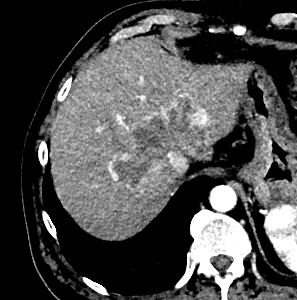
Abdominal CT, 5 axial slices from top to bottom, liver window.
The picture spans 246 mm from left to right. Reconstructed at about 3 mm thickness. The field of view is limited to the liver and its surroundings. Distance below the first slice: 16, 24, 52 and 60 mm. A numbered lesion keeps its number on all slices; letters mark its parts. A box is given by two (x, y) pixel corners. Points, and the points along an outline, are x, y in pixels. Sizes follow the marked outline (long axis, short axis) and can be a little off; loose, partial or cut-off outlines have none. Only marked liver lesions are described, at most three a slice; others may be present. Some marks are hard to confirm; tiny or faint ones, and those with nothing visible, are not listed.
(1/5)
(1) There is a large hypoattenuating lesion in the liver. It is hypoattenuating to the liver parenchyma by about 20 HU (55 versus 75 HU). Its outline is notched, as when neighboring lesions touch. It lies at (159, 136).
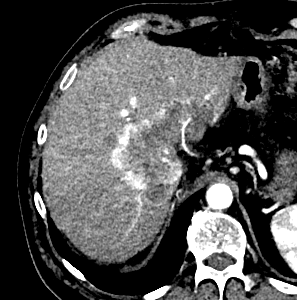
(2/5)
(1) There is a large hypoattenuating mass lesion in the liver. Its attenuation is about 60 HU; the adjacent liver is about 80 HU. Its attenuation is heterogeneous, from about 30 to 95 HU. Position: (180, 124).
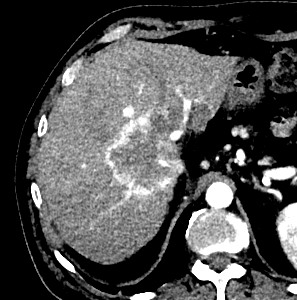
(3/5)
This slice shows two marked areas that join into one lesion outside it. (1a) Large part in the liver, at (141, 155). (1b) Ovoid hypoattenuating part, 26 by 16 mm, mostly in the left hepatic lobe, abutting the liver capsule, within (186, 105)-(211, 131). Part 1a could be a cluster of lesions or two adjacent lesions that have merged.
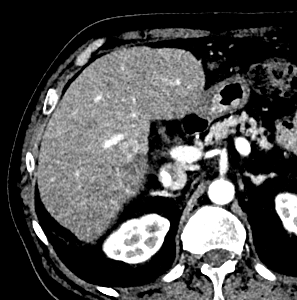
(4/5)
(1) A hypoattenuating focal lesion is seen in the right liver lobe. It is larger on the slices above. It is hypoattenuating to the liver parenchyma by about 25 HU (50 versus 75 HU). It lies at (131, 169).
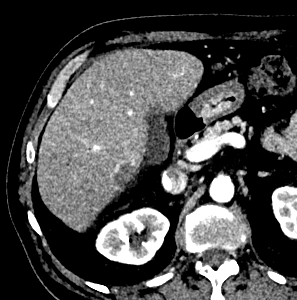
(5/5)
(1) An ovoid hypoattenuating lesion is seen in the right liver lobe. It is larger on the slices above. It is hypoattenuating to the liver parenchyma by about 30 HU (45 versus 75 HU). Position: (126, 171).
Conclusion: Marked liver lesions in both lobes, with areas that join one another between slices.